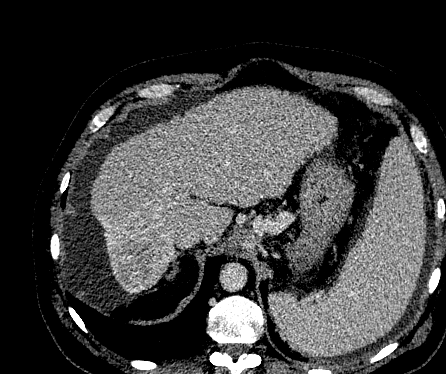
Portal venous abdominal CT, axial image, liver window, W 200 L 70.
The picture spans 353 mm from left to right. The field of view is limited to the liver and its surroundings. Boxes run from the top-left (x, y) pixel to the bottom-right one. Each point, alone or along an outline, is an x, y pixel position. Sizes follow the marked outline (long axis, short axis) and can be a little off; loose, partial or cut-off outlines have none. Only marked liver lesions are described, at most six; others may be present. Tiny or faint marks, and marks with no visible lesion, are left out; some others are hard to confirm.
- Findings: Mildly hypoattenuating lesion in the right hepatic lobe, toward the back, about 47 x 41 mm.
- Appearance: It is hypoattenuating to the liver parenchyma by about 15 HU (75 versus 90 HU).
- Position: Its bounding box is (115, 234) to (164, 287).
- Impression: Mildly hypoattenuating lesion in the right hepatic lobe, 4.7 cm on this slice.